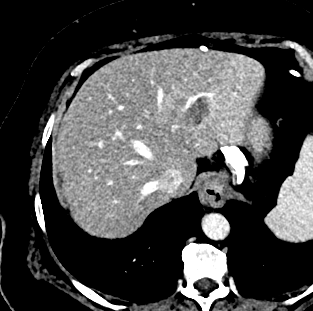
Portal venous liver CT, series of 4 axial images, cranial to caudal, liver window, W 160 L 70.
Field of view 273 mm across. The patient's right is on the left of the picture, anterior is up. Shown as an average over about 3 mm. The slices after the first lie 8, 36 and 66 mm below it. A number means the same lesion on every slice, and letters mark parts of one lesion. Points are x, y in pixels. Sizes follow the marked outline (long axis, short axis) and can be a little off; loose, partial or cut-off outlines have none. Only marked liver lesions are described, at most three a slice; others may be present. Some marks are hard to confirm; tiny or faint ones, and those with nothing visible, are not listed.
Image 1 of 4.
(1) There is a hypoattenuating lesion in the left lobe. Location on the image: (193, 112).
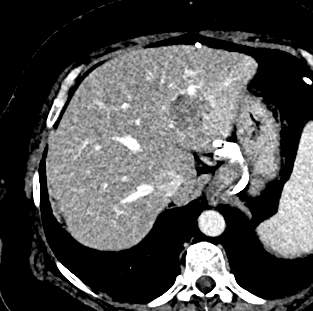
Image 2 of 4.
(1) Hypoattenuating lesion in the left liver lobe, about 38 by 30 mm. It is hypoattenuating to the liver parenchyma by about 25 HU (70 versus 95 HU).
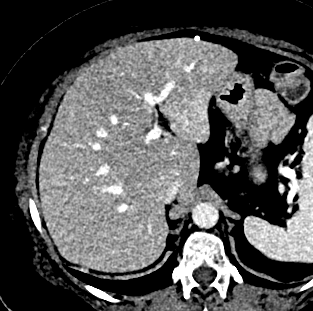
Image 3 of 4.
No liver lesion is outlined on this slice. The liver measures about 85 HU.
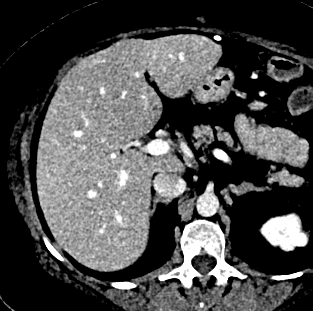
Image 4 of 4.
No marked lesion here. Liver attenuation is about 85 HU.
Impression: One marked liver lesion is seen on these slices in the left lobe.